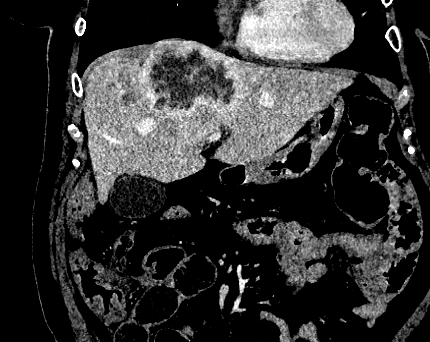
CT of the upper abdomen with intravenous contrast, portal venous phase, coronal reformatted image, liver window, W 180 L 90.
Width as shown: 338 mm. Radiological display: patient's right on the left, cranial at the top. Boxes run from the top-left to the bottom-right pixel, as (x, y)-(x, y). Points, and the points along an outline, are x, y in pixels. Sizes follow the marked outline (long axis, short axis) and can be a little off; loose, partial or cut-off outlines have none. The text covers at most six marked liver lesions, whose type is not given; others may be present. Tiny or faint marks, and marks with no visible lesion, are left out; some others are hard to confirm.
A large hypoattenuating mass is seen mainly in the left lobe, subcapsular. Its attenuation is about 55 HU; the adjacent liver is about 110 HU. It enhances only in part, measuring from about 20 to 135 HU. It lies at (181, 72).